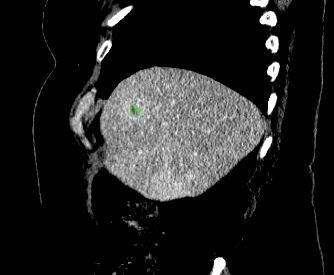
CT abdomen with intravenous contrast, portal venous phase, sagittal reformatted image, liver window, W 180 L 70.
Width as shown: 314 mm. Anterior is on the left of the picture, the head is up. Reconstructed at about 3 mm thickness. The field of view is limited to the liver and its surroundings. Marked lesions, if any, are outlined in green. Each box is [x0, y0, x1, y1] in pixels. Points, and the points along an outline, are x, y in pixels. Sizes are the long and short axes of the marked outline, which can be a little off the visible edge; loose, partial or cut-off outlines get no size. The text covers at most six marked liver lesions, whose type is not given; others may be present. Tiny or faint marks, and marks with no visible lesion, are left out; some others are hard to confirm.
Findings: Ovoid hypoattenuating lesion in the right lobe, about 10 x 7 mm. Its attenuation is about 65 HU; the adjacent liver is about 100 HU.
Impression: Ovoid hypoattenuating lesion, 1.0 cm, in the right lobe.